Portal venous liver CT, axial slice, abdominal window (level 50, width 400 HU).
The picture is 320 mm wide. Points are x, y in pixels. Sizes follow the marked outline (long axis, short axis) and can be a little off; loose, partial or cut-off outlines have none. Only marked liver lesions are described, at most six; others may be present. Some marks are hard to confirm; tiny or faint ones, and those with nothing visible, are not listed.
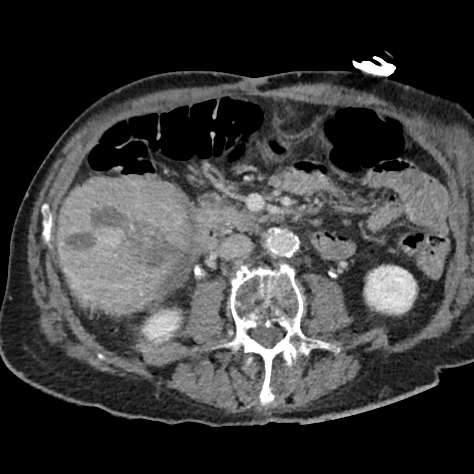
- Findings: A lesion is seen in the right hepatic lobe; it measures about 103 x 84 mm on this slice.
- Appearance: It enhances only in part, measuring from about 35 to 115 HU.
- Impression: Lesion in the right hepatic lobe, up to 10.3 cm here.